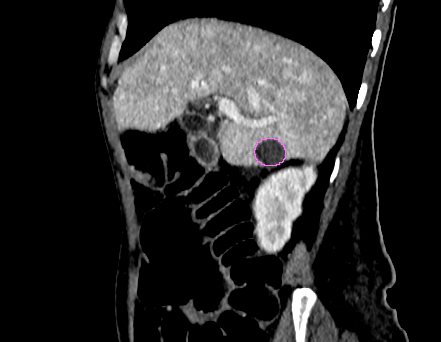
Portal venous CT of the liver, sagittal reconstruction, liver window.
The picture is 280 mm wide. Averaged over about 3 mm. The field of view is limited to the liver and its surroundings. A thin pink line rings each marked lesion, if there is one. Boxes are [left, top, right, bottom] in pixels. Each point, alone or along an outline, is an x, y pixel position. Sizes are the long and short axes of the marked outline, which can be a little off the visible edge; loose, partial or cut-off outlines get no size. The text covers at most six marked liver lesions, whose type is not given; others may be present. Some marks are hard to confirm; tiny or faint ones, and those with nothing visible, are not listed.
- Findings: This plane shows a round hypoattenuating lesion in the right hepatic lobe, about 19 by 17 mm.
- Appearance: Its attenuation is about 25 HU; the adjacent liver is about 95 HU. It is well defined.
- Impression: Round hypoattenuating lesion in the right hepatic lobe, up to 1.9 cm here.